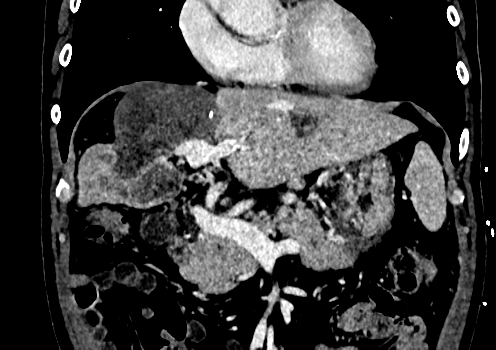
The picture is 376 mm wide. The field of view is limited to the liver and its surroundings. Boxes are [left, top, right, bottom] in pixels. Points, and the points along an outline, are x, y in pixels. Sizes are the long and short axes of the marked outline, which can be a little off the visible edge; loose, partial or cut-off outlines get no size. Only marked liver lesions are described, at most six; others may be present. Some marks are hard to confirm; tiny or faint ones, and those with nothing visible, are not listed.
Portal venous liver CT, coronal reformatted image, narrow liver window (level 90, width 180 HU).
Description: Two focal liver lesions are marked on this plane. (1) Large lobulated hypoattenuating mass lesion mainly in the right lobe, subcapsular, at (162, 116). (2) 2.4 x 2.1 cm rounded hypoattenuating lesion in the left liver lobe, within [289, 106, 319, 136]. Lesion 1 is hypoattenuating to the liver parenchyma by about 55 HU (50 versus 105 HU). It is partially enhancing, ranging from about 20 to 85 HU. It could be a cluster of lesions or two adjacent lesions that have merged.
IMPRESSION: Two liver lesions in both lobes on this plane.